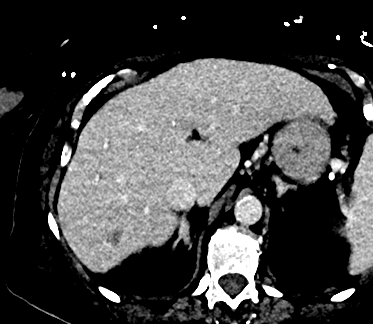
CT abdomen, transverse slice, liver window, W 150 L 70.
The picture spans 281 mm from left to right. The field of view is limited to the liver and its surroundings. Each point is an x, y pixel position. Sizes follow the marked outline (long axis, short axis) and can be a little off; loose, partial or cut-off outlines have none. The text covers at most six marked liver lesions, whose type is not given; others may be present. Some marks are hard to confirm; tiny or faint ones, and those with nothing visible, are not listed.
There is a hypoattenuating lesion in the right lobe, toward the back. It is larger on the slices above. It measures about 55 HU against about 95 HU in the liver around it. Location on the image: (114, 238).